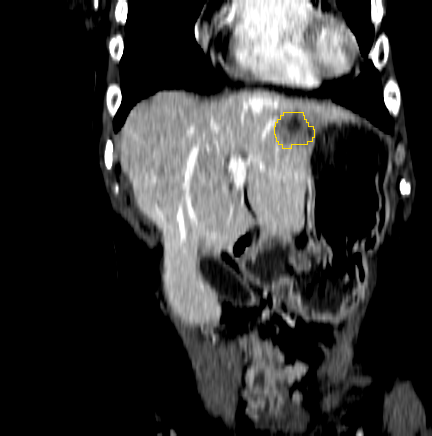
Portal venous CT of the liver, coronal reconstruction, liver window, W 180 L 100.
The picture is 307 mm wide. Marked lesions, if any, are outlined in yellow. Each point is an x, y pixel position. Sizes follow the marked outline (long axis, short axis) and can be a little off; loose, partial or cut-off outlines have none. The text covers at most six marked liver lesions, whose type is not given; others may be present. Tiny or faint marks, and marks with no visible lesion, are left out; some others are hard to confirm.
This plane shows a hypoattenuating focal lesion in the left liver lobe, about 28 by 25 mm. Its attenuation is about 80 HU; the adjacent liver is about 120 HU. It shows heterogeneous contrast enhancement, from about 40 to 100 HU.